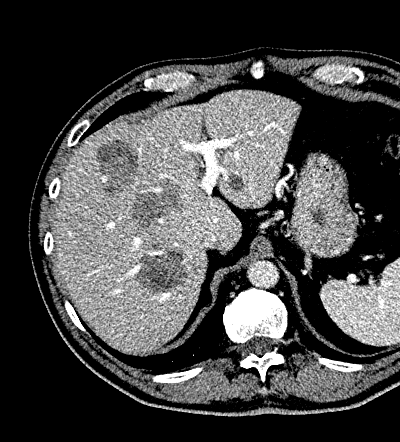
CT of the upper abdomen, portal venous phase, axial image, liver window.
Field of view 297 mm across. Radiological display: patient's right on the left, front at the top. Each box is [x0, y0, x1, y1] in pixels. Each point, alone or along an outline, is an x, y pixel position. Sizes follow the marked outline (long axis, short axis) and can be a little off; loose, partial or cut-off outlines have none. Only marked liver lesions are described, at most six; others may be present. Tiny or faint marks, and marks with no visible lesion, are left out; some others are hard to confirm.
- Findings: Four marked liver lesions are seen on this slice. (1) 41 by 31 mm hypoattenuating, poorly enhancing lesion in the right hepatic lobe, within [96, 140, 138, 195]. (2) Hypoattenuating, poorly enhancing mass, 39 by 30 mm, in the right liver lobe, within [137, 249, 186, 292]. (3) 41 by 25 mm poorly enhancing, hypoattenuating mass mainly in the right lobe, within [131, 180, 180, 225]. (4) Hypoattenuating lesion, 13 by 11 mm, in the left lobe, within [229, 175, 243, 190].
- Appearance: Lesion 1's attenuation is about 50 HU; the adjacent liver is about 85 HU.
- Impression: Four liver lesions in both lobes, the largest 4.1 cm on this slice. All are hypoattenuating to the liver.